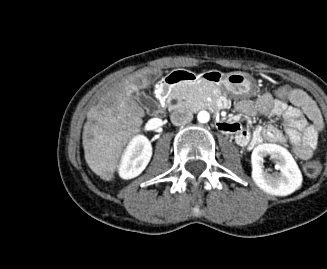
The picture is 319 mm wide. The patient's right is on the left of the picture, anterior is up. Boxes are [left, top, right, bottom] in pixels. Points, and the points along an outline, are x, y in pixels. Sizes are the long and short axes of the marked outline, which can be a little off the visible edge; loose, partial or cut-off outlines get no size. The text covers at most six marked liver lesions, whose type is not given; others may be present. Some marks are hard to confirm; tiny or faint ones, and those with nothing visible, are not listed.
CT of the upper abdomen, transverse slice, soft-tissue window, W 360 L 60.
{"findings": "At least two marked liver lesions are seen on this slice. (1) Hypoattenuating lesion, in the right hepatic lobe, anteriorly, at (112, 100). This slice passes near its lower end. (2) Hypoattenuating lesion, 8 x 6 mm, in the right hepatic lobe, within [86, 133, 93, 139]. At this size, lesion 2 is too small to characterize.", "appearance": "Lesion 1 measures about 70 HU against about 90 HU in the liver around it.", "impression": "Multiple liver lesions in the right lobe."}